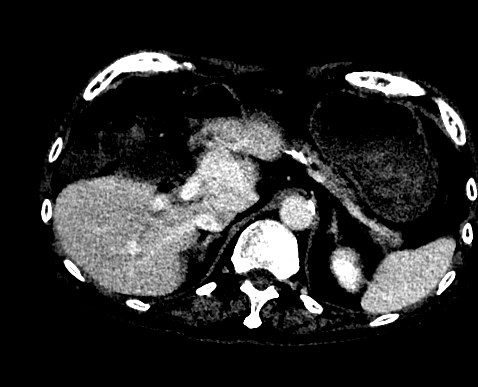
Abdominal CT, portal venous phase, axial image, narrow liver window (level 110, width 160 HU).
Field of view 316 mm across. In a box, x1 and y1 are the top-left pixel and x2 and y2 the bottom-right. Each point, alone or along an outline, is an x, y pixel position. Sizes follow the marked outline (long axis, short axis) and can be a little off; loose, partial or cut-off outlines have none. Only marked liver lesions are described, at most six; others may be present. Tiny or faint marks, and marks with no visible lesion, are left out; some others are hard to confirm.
On this image: This slice shows a hyperattenuating lesion in the liver. It is larger on the slices above. It measures about 155 HU against about 125 HU in the liver around it. Location on the image: (228, 184).
IMPRESSION: Hyperattenuating lesion in the liver on this slice.